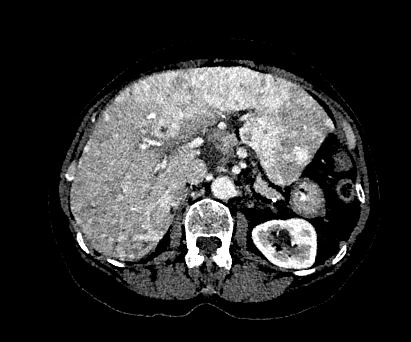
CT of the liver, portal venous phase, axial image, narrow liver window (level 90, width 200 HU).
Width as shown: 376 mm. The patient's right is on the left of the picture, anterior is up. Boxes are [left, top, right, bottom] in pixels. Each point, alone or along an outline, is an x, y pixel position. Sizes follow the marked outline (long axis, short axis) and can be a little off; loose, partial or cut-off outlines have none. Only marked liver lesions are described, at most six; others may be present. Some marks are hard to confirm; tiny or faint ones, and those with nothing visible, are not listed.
- Findings: This slice shows at least six marked areas, which belong to at least three liver lesions. (1a) Part with heterogeneous contrast enhancement in the left lobe, at (287, 148). (1b) Hypoattenuating part in the left liver lobe, at (283, 117). (1c) Part, in the left hepatic lobe, at (249, 87). (2) Hypoattenuating lesion, in the right hepatic lobe, toward the back, at (161, 225). (1d) Hyperattenuating part, in the liver, at (151, 114). (3) Hypoattenuating lesion, in the liver, at (163, 129).
- Appearance: Part 1a ranges from about 95 to 175 HU.
- Impression: Multiple liver lesions in both lobes.